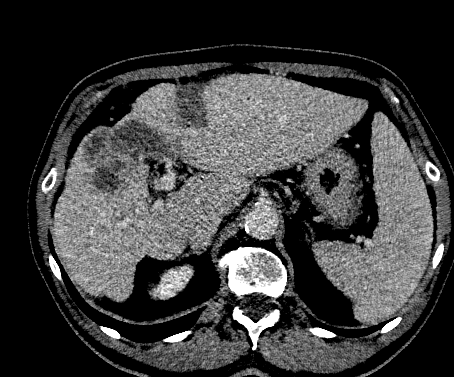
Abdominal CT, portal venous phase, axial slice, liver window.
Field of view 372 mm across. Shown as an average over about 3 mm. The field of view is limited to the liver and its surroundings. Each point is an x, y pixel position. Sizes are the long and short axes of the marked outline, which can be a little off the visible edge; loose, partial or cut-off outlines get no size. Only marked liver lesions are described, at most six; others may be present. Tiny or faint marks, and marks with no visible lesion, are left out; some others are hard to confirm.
On this image: One marked liver lesion appears as two separate parts on this slice. (1a) Lobulated hypoattenuating, poorly enhancing part, 74 x 55 mm overall, mainly in the right lobe, at (115, 154). (1b) Oval hypoattenuating, poorly enhancing part, 35 x 23 mm, in the liver, at (190, 98). Part 1a's attenuation is about 55 HU; the adjacent liver is about 100 HU. Its outline is notched, as when neighboring lesions touch.